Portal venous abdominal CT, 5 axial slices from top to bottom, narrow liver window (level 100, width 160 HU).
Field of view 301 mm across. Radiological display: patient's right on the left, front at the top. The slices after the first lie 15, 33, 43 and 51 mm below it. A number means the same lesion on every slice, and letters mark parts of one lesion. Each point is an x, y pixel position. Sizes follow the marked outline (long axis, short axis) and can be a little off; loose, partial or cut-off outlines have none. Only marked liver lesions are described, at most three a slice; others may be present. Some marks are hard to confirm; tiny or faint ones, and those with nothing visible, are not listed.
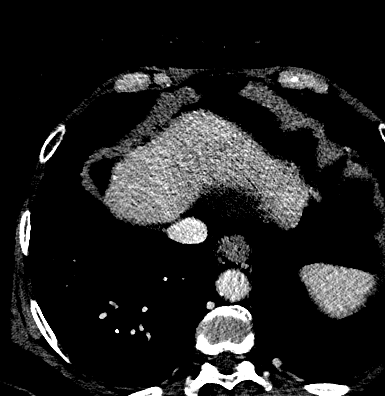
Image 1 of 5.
No marked lesion here. Liver attenuation is about 110 HU.
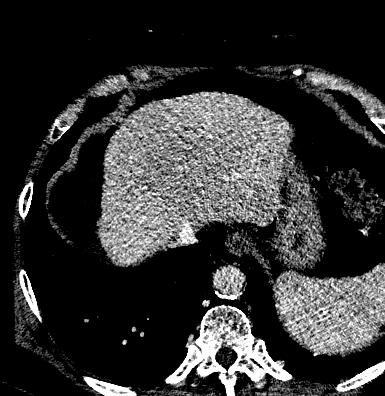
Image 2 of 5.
No marked lesion here. Liver attenuation is about 110 HU.
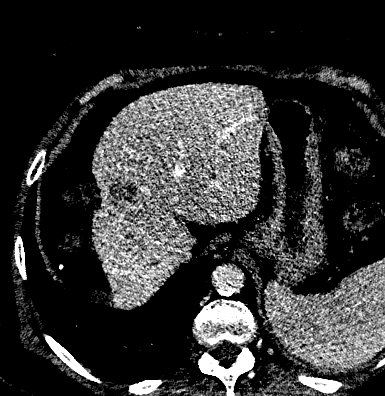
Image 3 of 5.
Two marked liver lesions are seen on this slice. (1) 23 by 20 mm hypoattenuating lesion in the liver, at (120, 193). (2) Hypoattenuating lesion, 5 mm, in the liver, at (155, 262). At this size, lesion 2 is too small to characterize. Lesion 1 measures about 60 HU against about 105 HU in the liver around it. It is partially enhancing, ranging from about 15 to 100 HU.
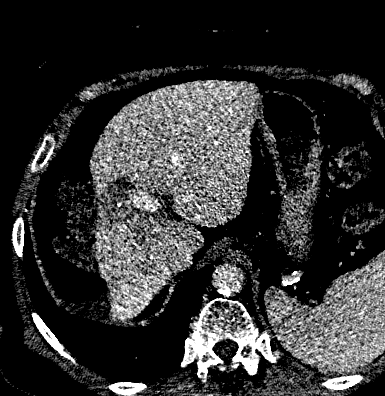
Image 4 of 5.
(1) Hypoattenuating lesion in the liver. It is hypoattenuating to the liver parenchyma by about 35 HU (65 versus 100 HU). It is partially enhancing, ranging from about 25 to 110 HU. It lies at (115, 202).
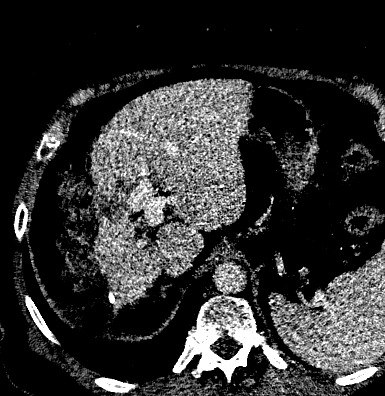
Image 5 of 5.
(1) This slice shows a hypoattenuating lesion in the liver. It is hypoattenuating to the liver parenchyma by about 45 HU (65 versus 110 HU). It enhances only in part, measuring from about 30 to 110 HU. Location on the image: (114, 206).
Conclusion: The scan holds two marked liver lesions.